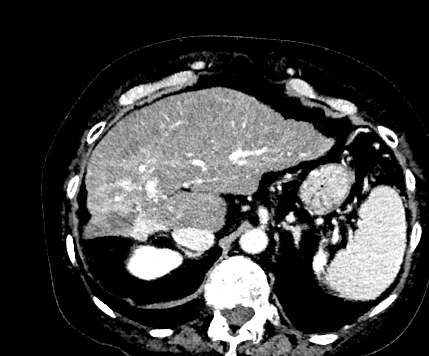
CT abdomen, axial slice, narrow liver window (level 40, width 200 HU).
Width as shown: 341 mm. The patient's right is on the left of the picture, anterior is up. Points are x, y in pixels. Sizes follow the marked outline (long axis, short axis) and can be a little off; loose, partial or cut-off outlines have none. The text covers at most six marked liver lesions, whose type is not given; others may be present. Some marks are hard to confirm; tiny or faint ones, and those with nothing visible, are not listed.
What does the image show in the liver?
Hypoattenuating lesion in the liver.
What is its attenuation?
It measures about 40 HU against about 70 HU in the liver around it.
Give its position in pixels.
It lies at (125, 221).